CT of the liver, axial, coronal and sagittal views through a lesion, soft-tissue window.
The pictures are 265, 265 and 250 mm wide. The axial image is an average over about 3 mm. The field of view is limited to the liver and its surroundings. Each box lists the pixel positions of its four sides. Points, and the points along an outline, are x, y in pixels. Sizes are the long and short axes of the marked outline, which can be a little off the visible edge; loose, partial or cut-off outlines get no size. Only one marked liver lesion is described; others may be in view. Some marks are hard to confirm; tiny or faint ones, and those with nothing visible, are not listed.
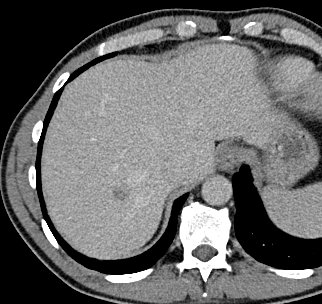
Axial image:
This slice shows an oval hypoattenuating lesion in the right hepatic lobe, about 13 x 10 mm. It is hypoattenuating to the liver parenchyma by about 45 HU (65 versus 110 HU). Its edge follows (115, 188) (122, 189) (127, 193) (127, 196) (124, 199) (115, 198) (113, 195) (113, 190).
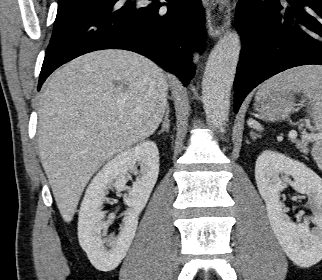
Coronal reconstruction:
14 x 7 mm. Outline: (114, 80) (120, 80) (125, 82) (128, 85) (128, 88) (123, 90) (120, 87) (113, 86) (112, 82).
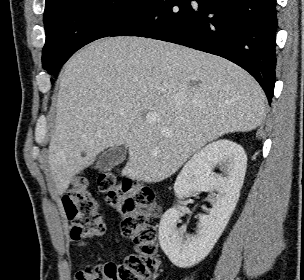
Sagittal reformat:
10 x 7 mm. Outline: (190, 80) (198, 80) (200, 82) (199, 85) (197, 87) (189, 86) (188, 82).
IMPRESSION: The lesion spans 14 mm transverse, 11 mm anteroposterior and 9 mm craniocaudal, volume about 0.57 mL.